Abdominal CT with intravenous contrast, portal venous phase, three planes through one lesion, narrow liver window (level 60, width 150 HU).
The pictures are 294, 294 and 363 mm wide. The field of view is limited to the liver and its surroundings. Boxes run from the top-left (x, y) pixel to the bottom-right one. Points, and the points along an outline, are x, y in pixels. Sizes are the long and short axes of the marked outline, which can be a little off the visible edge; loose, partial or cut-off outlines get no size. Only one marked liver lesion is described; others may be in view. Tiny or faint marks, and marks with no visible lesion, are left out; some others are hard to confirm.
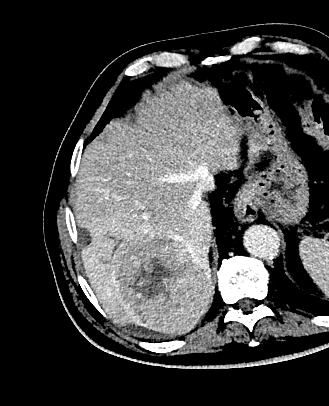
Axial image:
This slice shows a poorly enhancing, hypoattenuating focal lesion in the right liver lobe, about 16 x 14 mm. Its attenuation is about 40 HU; the adjacent liver is about 90 HU. Position: (76, 228) to (91, 245).
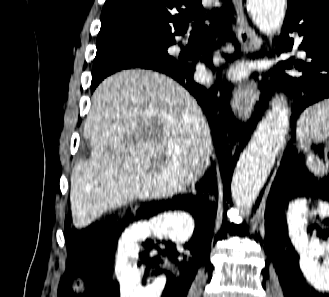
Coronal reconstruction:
20 x 14 mm. Its bounding box is (76, 139) to (90, 160).
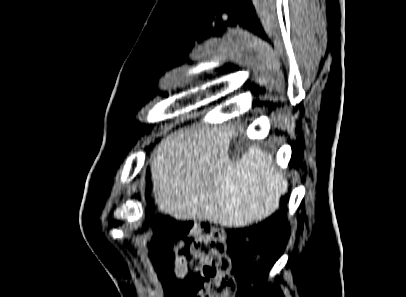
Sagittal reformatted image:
20 x 15 mm. It lies within (228, 139) to (245, 160).
Summary: The lesion is 1.4 x 1.6 x 2.0 cm in extent (transverse x anteroposterior x craniocaudal), about 2.2 mL.